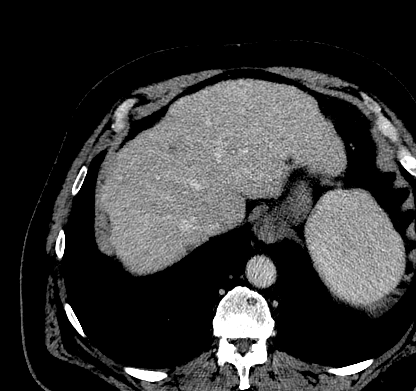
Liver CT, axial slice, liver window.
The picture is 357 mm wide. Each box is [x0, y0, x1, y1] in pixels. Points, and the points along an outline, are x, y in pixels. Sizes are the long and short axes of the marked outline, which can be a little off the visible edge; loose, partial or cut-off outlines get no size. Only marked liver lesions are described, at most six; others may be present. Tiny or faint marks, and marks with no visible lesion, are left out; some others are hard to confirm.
FINDINGS: Hypoattenuating lesion in the liver, about 0.6 cm. At this size it is too small to characterize. Its bounding box is [169, 145, 175, 151].
IMPRESSION: Hypoattenuating lesion, 6 mm, in the liver.